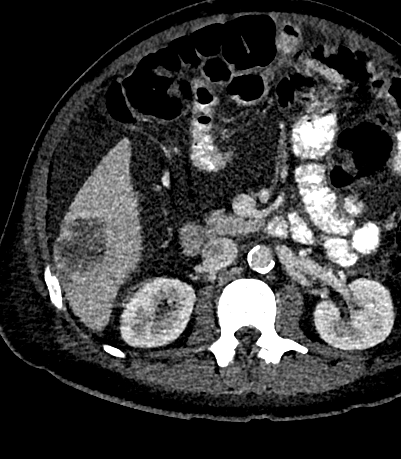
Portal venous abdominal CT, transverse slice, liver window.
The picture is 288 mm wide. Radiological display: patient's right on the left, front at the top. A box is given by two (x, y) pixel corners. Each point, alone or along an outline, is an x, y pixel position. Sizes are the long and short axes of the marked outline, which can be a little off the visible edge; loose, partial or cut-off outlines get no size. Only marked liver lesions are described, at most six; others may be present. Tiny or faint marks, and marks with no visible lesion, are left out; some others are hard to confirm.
- Findings: A poorly enhancing, hypoattenuating mass lesion is seen in the right lobe; it measures about 44 by 34 mm on this slice.
- Appearance: Its attenuation is about 55 HU; the adjacent liver is about 100 HU.
- Position: Its edge follows (77, 218) (97, 218) (105, 224) (105, 251) (103, 258) (99, 263) (83, 273) (68, 272) (59, 260) (56, 252) (57, 242) (68, 234) (68, 224).
- Impression: Poorly enhancing, hypoattenuating mass lesion, 4.4 cm, in the right lobe.